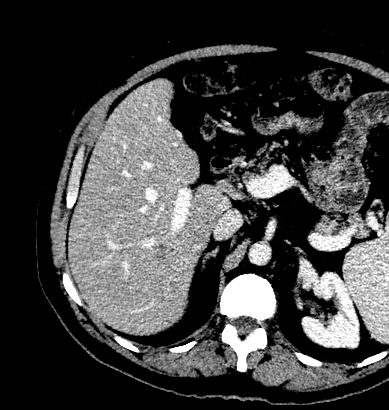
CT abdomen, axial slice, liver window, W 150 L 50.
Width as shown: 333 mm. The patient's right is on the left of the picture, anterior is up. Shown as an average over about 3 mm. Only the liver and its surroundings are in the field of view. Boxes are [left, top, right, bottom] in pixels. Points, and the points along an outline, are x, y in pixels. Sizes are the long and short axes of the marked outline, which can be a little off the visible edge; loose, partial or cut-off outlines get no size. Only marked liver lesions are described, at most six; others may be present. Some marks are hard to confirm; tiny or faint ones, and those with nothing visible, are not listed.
Description: Mildly hypoattenuating lesion in the right liver lobe. This slice passes near its upper end. It measures about 55 HU against about 70 HU in the liver around it. Location on the image: (162, 252).
Conclusion: Mildly hypoattenuating lesion in the right liver lobe.